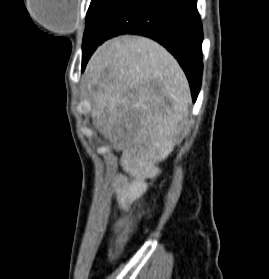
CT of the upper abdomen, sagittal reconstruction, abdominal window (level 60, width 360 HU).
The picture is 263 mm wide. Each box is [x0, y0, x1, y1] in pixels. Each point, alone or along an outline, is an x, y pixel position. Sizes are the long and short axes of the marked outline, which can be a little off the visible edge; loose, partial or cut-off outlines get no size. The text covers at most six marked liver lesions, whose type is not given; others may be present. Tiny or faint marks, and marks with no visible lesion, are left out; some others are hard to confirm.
On this image: Two focal liver lesions are marked on this plane. (1) Large hypoattenuating lesion in the right hepatic lobe, at (134, 125). (2) Hypoattenuating lesion in the right lobe, at (107, 70). Lesion 1 measures about 70 HU against about 95 HU in the liver around it. It may consist of adjoining lesions.
IMPRESSION: Multiple liver lesions in the right lobe.